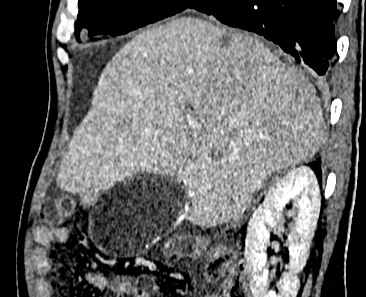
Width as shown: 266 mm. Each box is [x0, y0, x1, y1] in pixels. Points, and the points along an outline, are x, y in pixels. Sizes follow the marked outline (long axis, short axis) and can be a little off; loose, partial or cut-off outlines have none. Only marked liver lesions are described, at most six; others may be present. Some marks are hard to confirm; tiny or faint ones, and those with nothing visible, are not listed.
CT abdomen, sagittal reformatted image, narrow liver window (level 50, width 150 HU).
Findings: This plane shows at least two marked liver lesions. (1) Hypoattenuating focal lesion, 1.0 x 0.9 cm, in the right liver lobe, outline 224,34 231,39 229,46 221,46 219,42 220,37. (2) 1.0 x 0.8 cm hypoattenuating focal lesion in the right lobe, outline 215,149 221,149 221,156 218,160 214,160 210,156 211,151. Lesion 1 is hypoattenuating to the liver parenchyma by about 35 HU (35 versus 70 HU).
Conclusion: Multiple liver lesions in the right lobe, up to 1.0 cm here.